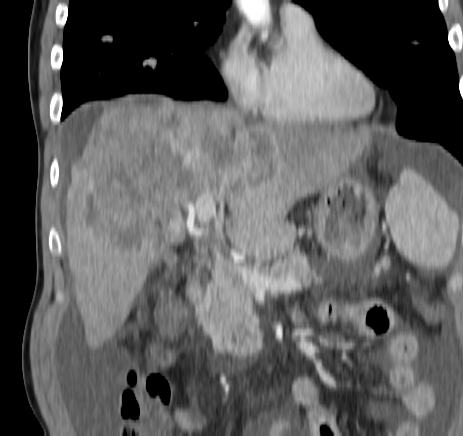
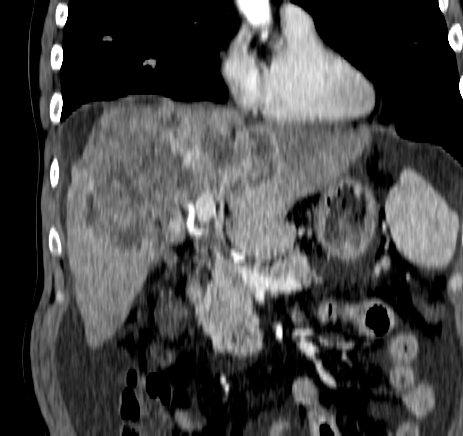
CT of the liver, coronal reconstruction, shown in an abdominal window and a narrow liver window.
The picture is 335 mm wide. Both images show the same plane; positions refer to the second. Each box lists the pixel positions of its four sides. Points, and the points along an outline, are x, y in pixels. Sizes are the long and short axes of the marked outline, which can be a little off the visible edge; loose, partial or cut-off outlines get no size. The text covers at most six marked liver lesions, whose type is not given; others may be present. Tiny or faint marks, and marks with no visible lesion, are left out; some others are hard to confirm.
Description: This plane shows two marked areas that join into one lesion outside it. (1a) Large hypoattenuating part in the liver, at (141, 180). (1b) Hypoattenuating part, in the liver, at (167, 124). Part 1a is hypoattenuating to the liver parenchyma by about 20 HU (55 versus 75 HU). Its outline is notched, as when neighboring lesions touch.